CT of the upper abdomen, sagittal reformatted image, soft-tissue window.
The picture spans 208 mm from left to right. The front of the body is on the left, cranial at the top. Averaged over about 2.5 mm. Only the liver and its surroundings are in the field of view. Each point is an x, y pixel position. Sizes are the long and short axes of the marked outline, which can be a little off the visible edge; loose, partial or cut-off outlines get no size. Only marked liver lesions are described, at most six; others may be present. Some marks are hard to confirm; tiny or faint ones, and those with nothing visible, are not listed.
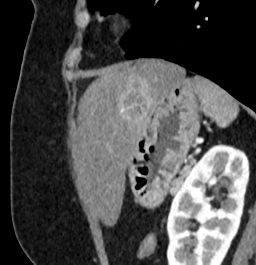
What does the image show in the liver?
There is a heterogeneous mass lesion in the liver, measuring about 3.6 x 2.1 cm.
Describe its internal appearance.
It is heterogeneous, ranging from about 55 to 110 HU.